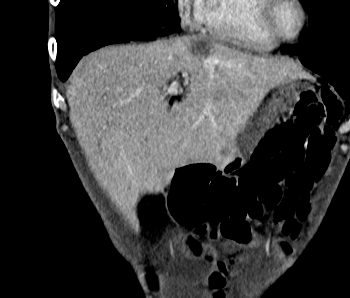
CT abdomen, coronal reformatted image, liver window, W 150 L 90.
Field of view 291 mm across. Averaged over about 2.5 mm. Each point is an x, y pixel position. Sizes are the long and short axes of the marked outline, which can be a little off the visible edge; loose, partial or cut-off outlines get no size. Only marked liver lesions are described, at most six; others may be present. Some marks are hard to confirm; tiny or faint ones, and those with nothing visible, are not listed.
Rounded hypoattenuating lesion in the left lobe, about 20 x 17 mm. It is hypoattenuating to the liver parenchyma by about 30 HU (70 versus 100 HU).